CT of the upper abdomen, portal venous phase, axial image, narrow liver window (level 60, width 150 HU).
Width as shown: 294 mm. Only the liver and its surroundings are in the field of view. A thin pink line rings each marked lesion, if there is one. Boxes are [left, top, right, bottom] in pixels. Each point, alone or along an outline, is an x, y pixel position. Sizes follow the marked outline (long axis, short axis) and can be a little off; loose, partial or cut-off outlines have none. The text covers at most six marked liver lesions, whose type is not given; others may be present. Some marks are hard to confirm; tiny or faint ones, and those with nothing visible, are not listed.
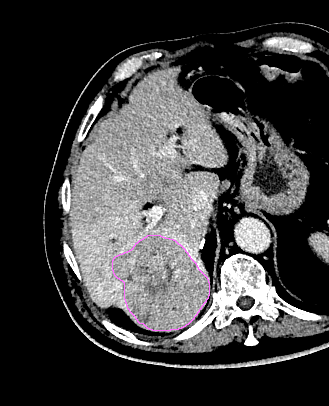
There is a mildly hypoattenuating lesion in the right liver lobe, measuring about 90 by 79 mm. It is hypoattenuating to the liver parenchyma by about 15 HU (80 versus 95 HU).